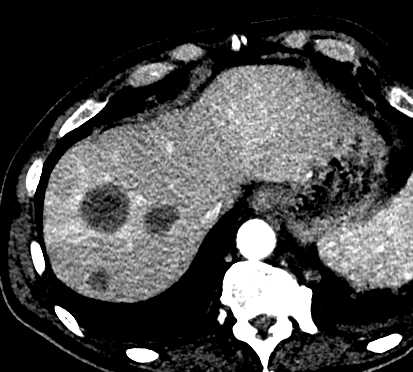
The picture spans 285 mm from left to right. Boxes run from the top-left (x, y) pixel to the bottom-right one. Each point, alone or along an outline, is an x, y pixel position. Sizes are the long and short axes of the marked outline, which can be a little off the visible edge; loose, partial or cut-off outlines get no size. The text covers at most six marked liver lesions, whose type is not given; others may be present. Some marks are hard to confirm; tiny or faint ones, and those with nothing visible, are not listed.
CT abdomen, axial slice, liver window, W 200 L 90.
- Findings: Three marked liver lesions are seen on this slice. (1) 3.5 x 3.3 cm round hypoattenuating mass in the right liver lobe, outline 105,184 111,184 119,187 125,193 129,201 128,214 125,222 118,229 111,232 97,230 89,226 83,219 80,211 81,203 86,193 97,186. (2) 2.5 x 2.0 cm hypoattenuating focal lesion in the right liver lobe, outline 160,205 173,206 178,212 178,218 167,231 163,233 152,233 147,229 144,218 151,208. (3) 1.7 x 1.5 cm hypoattenuating lesion in the right liver lobe, posteriorly, outline 99,268 105,269 109,274 108,287 103,292 93,290 88,283 88,278 90,275.
- Appearance: Lesion 1's attenuation is about 40 HU; the adjacent liver is about 120 HU. It is well defined.
- Impression: Three liver lesions in the right lobe, the largest 3.5 cm on this slice. All are hypoattenuating to the liver.